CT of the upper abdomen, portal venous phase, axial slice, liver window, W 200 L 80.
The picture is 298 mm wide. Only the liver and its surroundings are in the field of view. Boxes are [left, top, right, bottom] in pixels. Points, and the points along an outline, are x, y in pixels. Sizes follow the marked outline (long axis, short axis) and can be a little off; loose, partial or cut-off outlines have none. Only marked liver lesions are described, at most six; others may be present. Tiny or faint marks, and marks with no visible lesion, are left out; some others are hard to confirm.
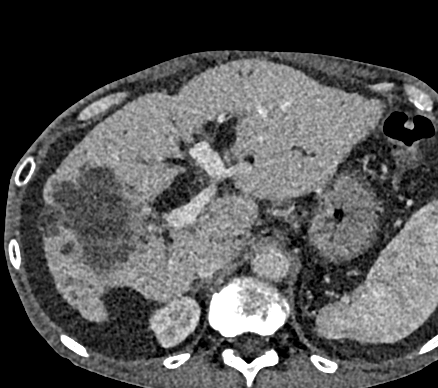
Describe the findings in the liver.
This slice shows a large hypoattenuating mass in the right lobe.
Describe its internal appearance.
It measures about 45 HU against about 95 HU in the liver around it. It is partially enhancing, ranging from about 25 to 80 HU.
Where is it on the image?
Position: (105, 227).